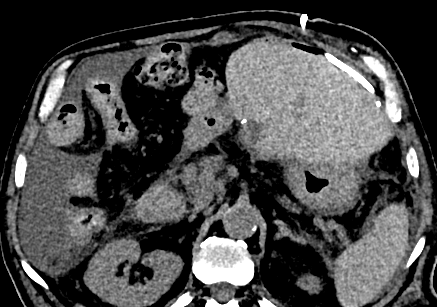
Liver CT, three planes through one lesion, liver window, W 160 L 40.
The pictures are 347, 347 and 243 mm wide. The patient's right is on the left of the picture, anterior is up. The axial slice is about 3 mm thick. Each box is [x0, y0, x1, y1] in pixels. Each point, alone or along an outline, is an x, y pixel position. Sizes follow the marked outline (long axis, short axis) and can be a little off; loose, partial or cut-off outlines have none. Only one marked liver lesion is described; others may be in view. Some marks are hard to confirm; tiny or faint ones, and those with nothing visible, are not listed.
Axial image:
An ovoid lesion is seen in the left lobe; it measures about 1.7 x 1.2 cm on this slice. Location on the image: [245, 121, 259, 142].
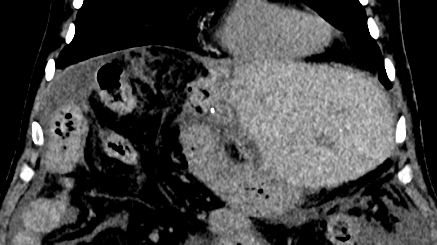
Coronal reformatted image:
It lies at (252, 153).
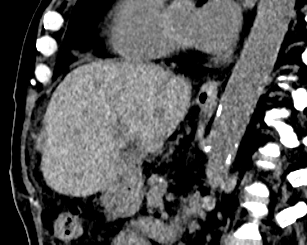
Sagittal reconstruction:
It lies at (131, 152).
Conclusion: Ovoid lesion in the left lobe.